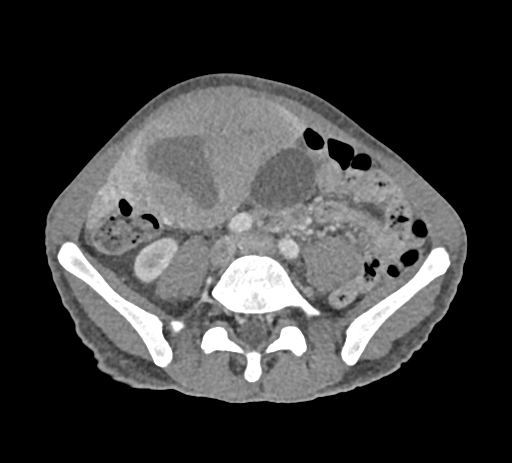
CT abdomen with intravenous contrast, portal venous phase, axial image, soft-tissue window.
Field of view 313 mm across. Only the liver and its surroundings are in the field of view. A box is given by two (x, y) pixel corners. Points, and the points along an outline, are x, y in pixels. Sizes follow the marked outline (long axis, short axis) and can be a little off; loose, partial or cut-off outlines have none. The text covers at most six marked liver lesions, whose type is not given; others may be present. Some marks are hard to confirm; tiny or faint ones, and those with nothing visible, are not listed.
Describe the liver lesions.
A hypoattenuating lesion is seen in the liver; it measures about 95 x 75 mm on this slice.
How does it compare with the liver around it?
It measures about 75 HU against about 100 HU in the liver around it. It is partially enhancing, ranging from about 30 to 90 HU.
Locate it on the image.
Position: (139, 100)-(291, 226).